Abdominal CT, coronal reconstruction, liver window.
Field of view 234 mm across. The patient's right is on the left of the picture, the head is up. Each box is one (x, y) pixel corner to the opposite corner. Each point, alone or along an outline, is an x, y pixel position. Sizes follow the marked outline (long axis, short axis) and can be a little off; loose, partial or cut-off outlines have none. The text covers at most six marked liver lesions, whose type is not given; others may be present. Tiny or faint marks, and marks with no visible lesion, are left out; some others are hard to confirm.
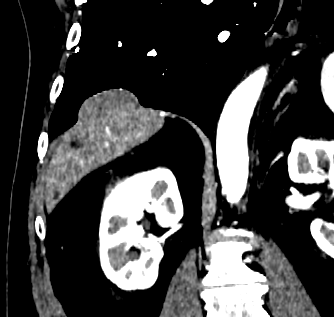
Findings: Two focal liver lesions are marked on this plane. (1) Hypoattenuating focal lesion, 0.9 cm, in the right hepatic lobe, within (70, 139) to (81, 149). (2) 0.5 cm hypoattenuating lesion in the right hepatic lobe, within (54, 191) to (59, 196). Lesion 2 is too small to characterize.
Summary: Multiple liver lesions in the right lobe, up to 9 mm here.